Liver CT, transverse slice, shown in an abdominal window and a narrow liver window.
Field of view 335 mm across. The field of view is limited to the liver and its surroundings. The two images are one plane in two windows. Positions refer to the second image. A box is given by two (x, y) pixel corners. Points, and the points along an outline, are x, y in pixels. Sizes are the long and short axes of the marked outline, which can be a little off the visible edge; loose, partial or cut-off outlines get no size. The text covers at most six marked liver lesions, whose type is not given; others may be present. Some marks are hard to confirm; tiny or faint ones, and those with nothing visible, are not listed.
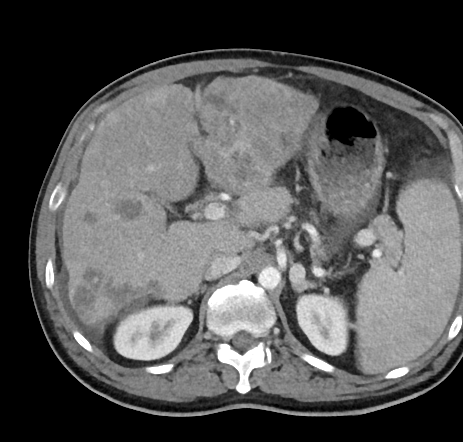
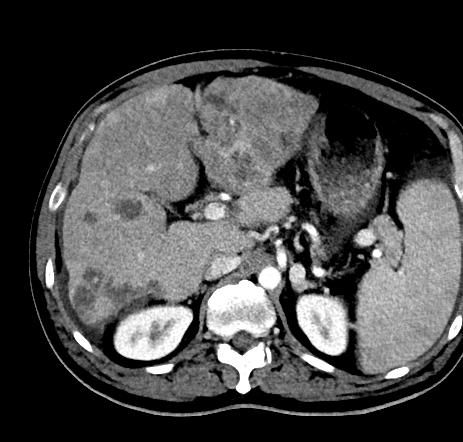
Description: This slice shows at least six marked areas, which belong to at least three liver lesions. (1a) Large hypoattenuating part in the right liver lobe, at (95, 283). This slice passes near its lower end. (2) Heterogeneous lesion, in the left lobe, at (222, 124). (1b) Hypoattenuating part, in the right liver lobe, at (127, 209). It is larger on the slices above. (3) Hypoattenuating lesion in the left lobe, at (242, 162). (1c) Hypoattenuating part, in the left lobe, at (287, 141). It is larger on the slices above. (1d) Round hypoattenuating part in the right liver lobe, at (89, 217). This slice passes near its lower end. Part 1a is hypoattenuating to the liver parenchyma by about 30 HU (55 versus 85 HU). Its outline is notched, as when neighboring lesions touch.
Summary: Multiple liver lesions in both lobes.